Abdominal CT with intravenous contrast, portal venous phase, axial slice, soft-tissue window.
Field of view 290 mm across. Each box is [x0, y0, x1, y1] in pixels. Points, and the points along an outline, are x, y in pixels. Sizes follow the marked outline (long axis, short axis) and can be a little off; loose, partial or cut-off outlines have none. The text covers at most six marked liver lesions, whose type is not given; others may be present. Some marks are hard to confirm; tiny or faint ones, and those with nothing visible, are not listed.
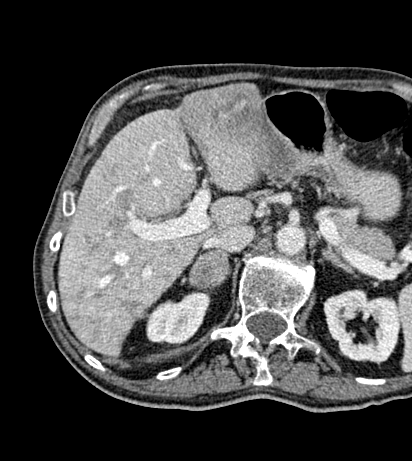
On this image: This slice shows five marked areas, which belong to four liver lesions. (1) Hypoattenuating mass in the left liver lobe, at (237, 115). (2) 1.4 x 1.2 cm hypoattenuating lesion in the right liver lobe, outline 125,191 130,192 133,199 130,208 127,210 121,208 117,200 118,195. (3) Hypoattenuating lesion in the right liver lobe, at (115, 224). (4a) Hypoattenuating part in the right hepatic lobe, posteriorly, at (95, 329). It is larger on the slices below. (4b) Hypoattenuating part in the right hepatic lobe, posteriorly, at (83, 293). It is larger on the slices below. Lesion 1's attenuation is about 70 HU; the adjacent liver is about 100 HU. It shows heterogeneous contrast enhancement, from about 40 to 110 HU.
Conclusion: Multiple liver lesions in both lobes. All are hypoattenuating to the liver.